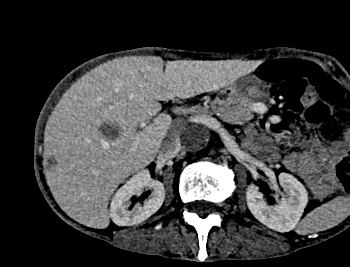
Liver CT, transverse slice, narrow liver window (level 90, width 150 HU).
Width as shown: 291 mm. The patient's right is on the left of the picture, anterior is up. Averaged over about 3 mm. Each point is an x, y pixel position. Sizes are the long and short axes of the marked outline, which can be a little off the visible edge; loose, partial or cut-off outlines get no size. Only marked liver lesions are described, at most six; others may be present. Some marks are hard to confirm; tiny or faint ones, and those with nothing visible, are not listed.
Two marked liver lesions are seen on this slice. (1) Hypoattenuating focal lesion, 18 x 14 mm, in the right liver lobe, at (111, 132). (2) Hypoattenuating lesion, in the right hepatic lobe, at (51, 162). This slice passes near its upper end. Lesion 1 measures about 60 HU against about 95 HU in the liver around it.